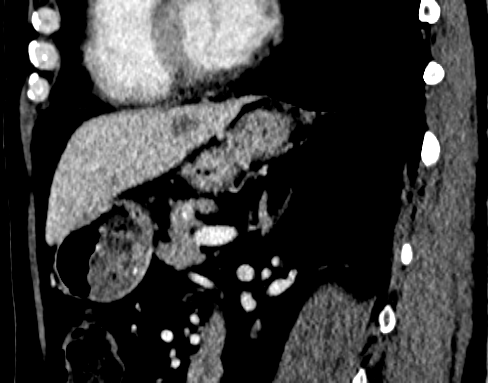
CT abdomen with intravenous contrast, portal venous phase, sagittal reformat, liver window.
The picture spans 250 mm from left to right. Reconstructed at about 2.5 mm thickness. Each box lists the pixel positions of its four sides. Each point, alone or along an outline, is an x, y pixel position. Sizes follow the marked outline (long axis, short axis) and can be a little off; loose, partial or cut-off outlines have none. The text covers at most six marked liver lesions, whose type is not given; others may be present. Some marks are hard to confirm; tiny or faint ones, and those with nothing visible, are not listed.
This plane shows two marked liver lesions. (1) 15 by 11 mm oval hypoattenuating lesion in the left hepatic lobe, within left=171, top=115, right=199, bottom=136. (2) Hypoattenuating lesion, in the left hepatic lobe, at (113, 181). This plane passes near its edge. Lesion 1's attenuation is about 60 HU; the adjacent liver is about 100 HU.